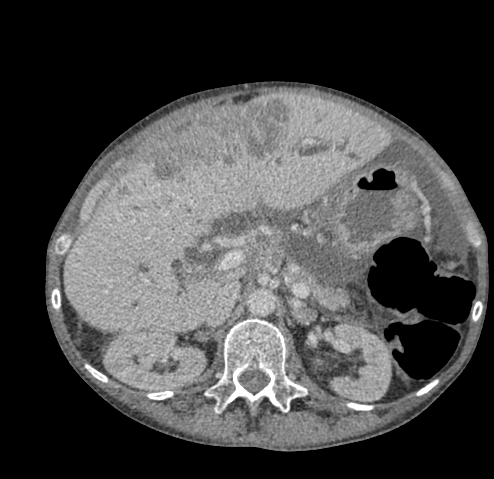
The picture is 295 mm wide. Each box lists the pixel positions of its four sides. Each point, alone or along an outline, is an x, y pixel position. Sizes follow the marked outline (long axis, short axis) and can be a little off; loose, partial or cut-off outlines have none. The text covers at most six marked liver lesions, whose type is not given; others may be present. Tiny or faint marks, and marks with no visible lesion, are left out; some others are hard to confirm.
CT of the liver with intravenous contrast, portal venous phase, axial image, soft-tissue window.
This slice shows two marked liver lesions. (1) Hypoattenuating lesion, 89 by 34 mm, mostly in the left hepatic lobe, outline (272, 99) (281, 100) (289, 109) (288, 119) (284, 126) (284, 137) (275, 152) (257, 158) (240, 151) (235, 155) (231, 164) (219, 160) (201, 165) (187, 172) (181, 179) (157, 177) (154, 171) (153, 156) (164, 132) (184, 121) (206, 113) (229, 107) (244, 107) (256, 101). (2) Hypoattenuating lesion, in the right liver lobe, at (123, 190). This slice passes near its lower end. Lesion 1 is hypoattenuating to the liver parenchyma by about 30 HU (70 versus 100 HU).